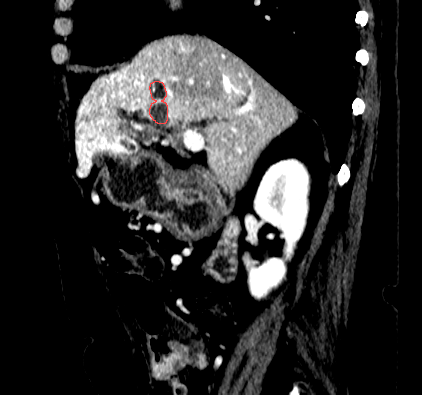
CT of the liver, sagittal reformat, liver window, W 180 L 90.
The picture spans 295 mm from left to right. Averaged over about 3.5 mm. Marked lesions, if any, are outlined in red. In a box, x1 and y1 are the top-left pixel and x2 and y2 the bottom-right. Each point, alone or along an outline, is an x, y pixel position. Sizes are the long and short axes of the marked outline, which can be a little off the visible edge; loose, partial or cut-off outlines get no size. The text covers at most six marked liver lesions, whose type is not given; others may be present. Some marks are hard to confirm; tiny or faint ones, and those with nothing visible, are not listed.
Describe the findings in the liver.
Lobulated hypoattenuating lesion in the liver, about 29 x 12 mm overall.
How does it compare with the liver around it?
It measures about 45 HU against about 120 HU in the liver around it. It could be a cluster of lesions or two adjacent lesions that have merged. It is well defined.